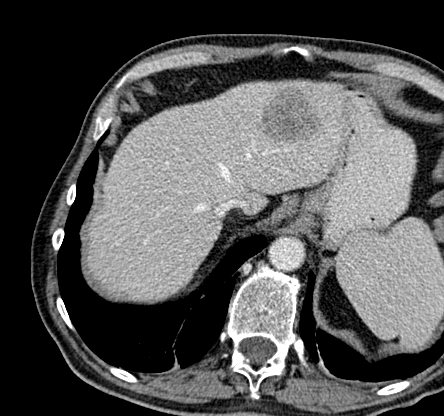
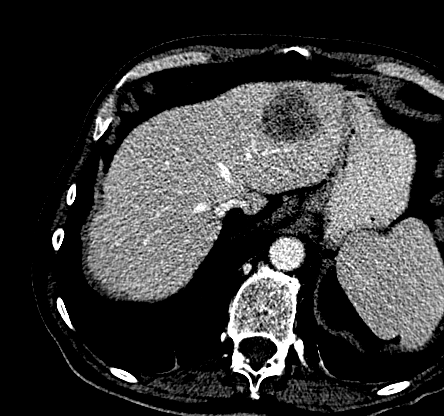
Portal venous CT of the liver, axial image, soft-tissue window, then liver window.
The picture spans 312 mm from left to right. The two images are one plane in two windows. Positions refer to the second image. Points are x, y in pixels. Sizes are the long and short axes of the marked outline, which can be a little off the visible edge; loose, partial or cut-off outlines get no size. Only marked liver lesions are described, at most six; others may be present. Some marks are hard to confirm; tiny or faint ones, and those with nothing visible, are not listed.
{"findings": "This slice shows a round hypoattenuating mass lesion in the left lobe, about 4.2 x 3.8 cm.", "appearance": "It is hypoattenuating to the liver parenchyma by about 50 HU (65 versus 115 HU).", "impression": "Round hypoattenuating mass lesion, 4.2 cm, in the left lobe."}